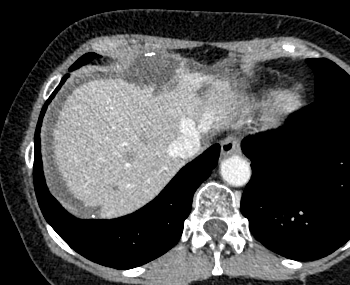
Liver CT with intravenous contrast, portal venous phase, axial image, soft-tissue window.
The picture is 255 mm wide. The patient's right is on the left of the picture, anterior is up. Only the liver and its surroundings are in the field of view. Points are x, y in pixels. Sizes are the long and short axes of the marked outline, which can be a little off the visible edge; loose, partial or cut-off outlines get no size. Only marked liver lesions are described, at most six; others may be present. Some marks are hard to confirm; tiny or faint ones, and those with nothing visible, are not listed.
{"findings": "This slice shows at least three marked liver lesions. (1) Hypoattenuating lesion, in the left hepatic lobe, at (207, 91). (2) 7 mm hypoattenuating lesion in the right liver lobe, at (129, 156). (3) Hypoattenuating focal lesion, 6 x 4 mm, in the right liver lobe, at (143, 137). At this size, lesions 2 and 3 are too small to characterize.", "appearance": "Lesion 1 is hypoattenuating to the liver parenchyma by about 45 HU (75 versus 120 HU).", "impression": "Multiple liver lesions in both lobes. All are hypoattenuating to the liver."}